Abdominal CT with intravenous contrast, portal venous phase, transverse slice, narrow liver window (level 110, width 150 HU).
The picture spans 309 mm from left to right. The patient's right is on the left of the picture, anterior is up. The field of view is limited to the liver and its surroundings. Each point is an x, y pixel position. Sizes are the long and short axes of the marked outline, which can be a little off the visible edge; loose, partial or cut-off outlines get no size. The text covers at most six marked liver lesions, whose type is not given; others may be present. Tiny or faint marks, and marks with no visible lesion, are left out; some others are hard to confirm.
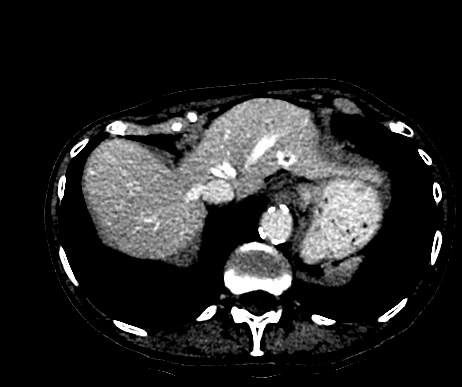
- Findings: A faintly hypoattenuating focal lesion is seen in the liver.
- Position: (285, 158).
- Impression: Faintly hypoattenuating focal lesion in the liver on this slice.